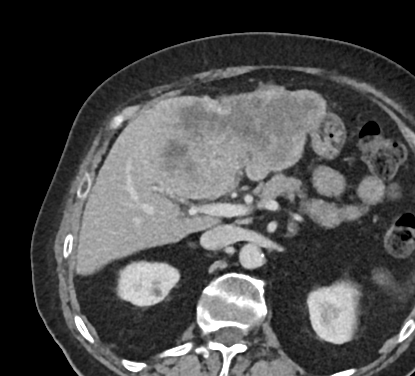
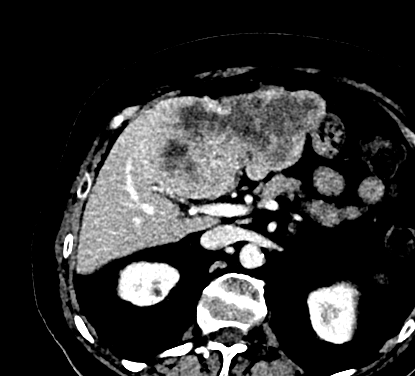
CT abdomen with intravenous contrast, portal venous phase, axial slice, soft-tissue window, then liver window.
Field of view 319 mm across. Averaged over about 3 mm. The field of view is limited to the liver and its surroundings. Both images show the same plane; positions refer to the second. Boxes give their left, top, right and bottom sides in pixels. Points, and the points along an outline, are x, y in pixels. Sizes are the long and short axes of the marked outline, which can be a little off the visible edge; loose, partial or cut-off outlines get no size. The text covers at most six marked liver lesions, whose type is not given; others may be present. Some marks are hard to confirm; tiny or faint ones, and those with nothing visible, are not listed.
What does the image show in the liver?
A large hypoattenuating mass is seen mainly in the left lobe.
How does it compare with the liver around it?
It measures about 50 HU against about 95 HU in the liver around it. It is partially enhancing, ranging from about 30 to 85 HU. It may consist of adjoining lesions.
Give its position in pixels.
Position: (270, 127).